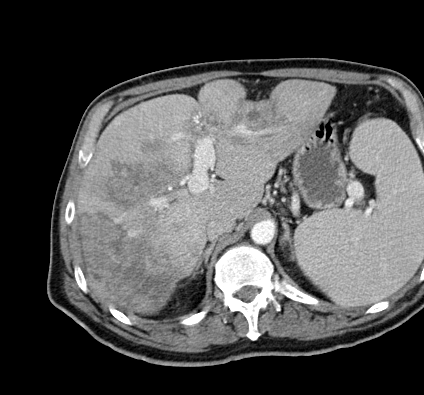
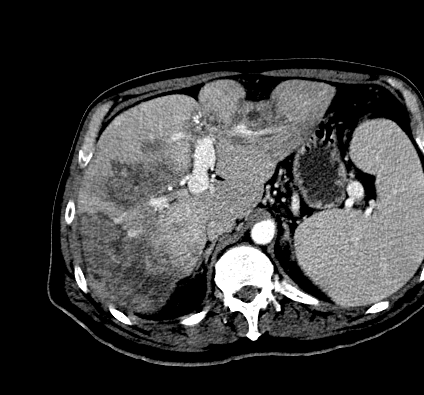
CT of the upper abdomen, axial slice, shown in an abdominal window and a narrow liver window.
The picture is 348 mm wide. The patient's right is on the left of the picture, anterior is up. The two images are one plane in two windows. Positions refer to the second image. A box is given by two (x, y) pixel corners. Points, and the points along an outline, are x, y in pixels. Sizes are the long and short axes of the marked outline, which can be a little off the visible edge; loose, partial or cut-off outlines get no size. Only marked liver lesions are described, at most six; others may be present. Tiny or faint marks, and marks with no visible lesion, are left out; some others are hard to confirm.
Findings: There are at least five marked areas on this slice; they are parts of at least two liver lesions. (1a) Large hypoattenuating part, in the right lobe, at (133, 266). (1b) Hypoattenuating part, 6.4 x 4.4 cm overall, mostly in the right hepatic lobe, outline (147, 140) (158, 141) (162, 144) (163, 153) (178, 174) (178, 178) (158, 194) (151, 195) (143, 205) (132, 209) (122, 209) (110, 201) (106, 197) (104, 191) (104, 184) (113, 171) (111, 162) (119, 161) (122, 163) (134, 164) (146, 161) (148, 159) (142, 152) (141, 145). (1c) Hypoattenuating part, 4.5 x 2.6 cm, in the left liver lobe, abutting the liver capsule, outline (269, 99) (274, 99) (277, 102) (279, 109) (285, 117) (283, 123) (263, 132) (252, 131) (240, 123) (231, 125) (232, 118) (238, 109) (240, 101) (242, 100) (249, 102) (258, 102). (1d) Hypoattenuating part in the left hepatic lobe, at (237, 139). (2) Hypoattenuating focal lesion, in the left liver lobe, at (213, 123). Part 1a is hypoattenuating to the liver parenchyma by about 30 HU (60 versus 90 HU).
IMPRESSION: Multiple liver lesions in both lobes. All are hypoattenuating to the liver.